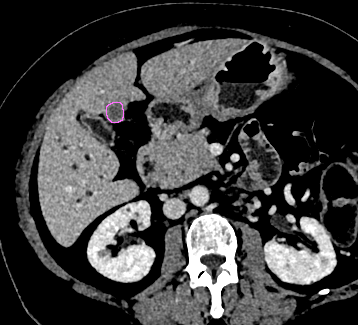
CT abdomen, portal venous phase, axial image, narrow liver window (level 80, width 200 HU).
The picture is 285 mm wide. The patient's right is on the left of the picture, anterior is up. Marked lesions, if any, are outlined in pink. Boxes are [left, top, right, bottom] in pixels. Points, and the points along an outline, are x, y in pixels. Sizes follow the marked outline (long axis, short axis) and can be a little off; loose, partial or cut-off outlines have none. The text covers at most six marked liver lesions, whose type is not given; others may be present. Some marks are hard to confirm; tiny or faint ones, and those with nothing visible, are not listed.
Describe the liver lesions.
This slice shows a round hypoattenuating, poorly enhancing lesion in the liver, subcapsular, about 16 by 14 mm.
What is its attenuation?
Its attenuation is about 50 HU; the adjacent liver is about 85 HU.